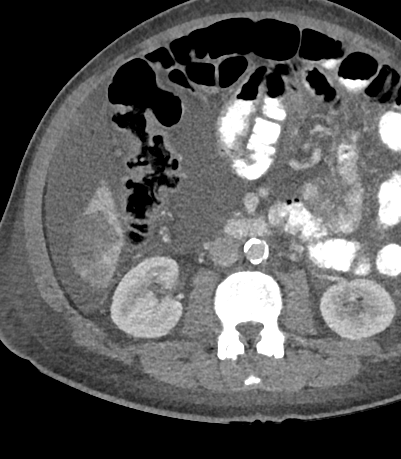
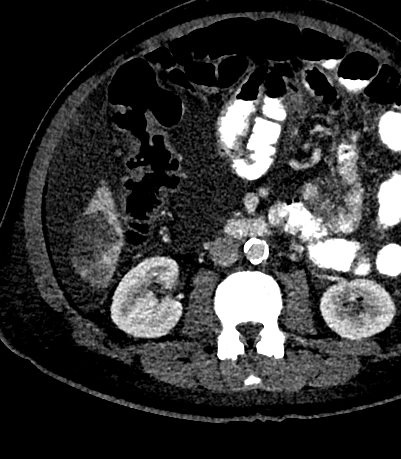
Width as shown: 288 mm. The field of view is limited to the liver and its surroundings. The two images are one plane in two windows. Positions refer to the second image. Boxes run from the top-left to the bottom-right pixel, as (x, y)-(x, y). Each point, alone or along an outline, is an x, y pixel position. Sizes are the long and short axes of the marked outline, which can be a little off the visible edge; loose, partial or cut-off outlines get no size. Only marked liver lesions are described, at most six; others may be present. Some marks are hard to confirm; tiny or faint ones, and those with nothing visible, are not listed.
Abdominal CT, portal venous phase, transverse slice, shown in an abdominal window and a narrow liver window.
- Findings: This slice shows a mass lesion in the right hepatic lobe.
- Position: It lies at (92, 236).
- Impression: Mass lesion in the right hepatic lobe.